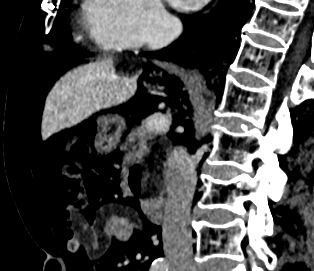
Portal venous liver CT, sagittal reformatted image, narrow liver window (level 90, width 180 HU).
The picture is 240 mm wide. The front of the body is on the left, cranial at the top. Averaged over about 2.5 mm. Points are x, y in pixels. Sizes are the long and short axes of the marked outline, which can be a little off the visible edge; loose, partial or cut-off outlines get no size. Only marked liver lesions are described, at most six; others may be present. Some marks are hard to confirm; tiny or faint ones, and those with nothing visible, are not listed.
Description: This plane shows a hypoattenuating focal lesion in the left lobe, subcapsular, about 22 x 18 mm. Its attenuation is about 10 HU; the adjacent liver is about 115 HU.
Impression: Hypoattenuating focal lesion in the left lobe, up to 2.2 cm here.